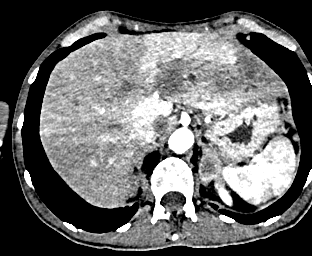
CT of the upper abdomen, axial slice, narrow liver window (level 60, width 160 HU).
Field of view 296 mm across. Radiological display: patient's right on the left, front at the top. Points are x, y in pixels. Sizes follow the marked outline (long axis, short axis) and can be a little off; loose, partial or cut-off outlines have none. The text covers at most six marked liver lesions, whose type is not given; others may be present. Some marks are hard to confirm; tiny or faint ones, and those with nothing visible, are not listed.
Description: Two marked liver lesions are seen on this slice. (1) Large hypoattenuating mass, in the left lobe, at (248, 73). (2) Hypoattenuating lesion, 19 by 16 mm, in the liver, at (160, 124). Lesion 1 measures about 65 HU against about 100 HU in the liver around it. It could be a cluster of lesions or two adjacent lesions that have merged.
Impression: Multiple liver lesions.